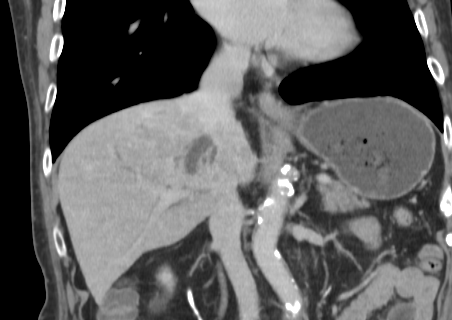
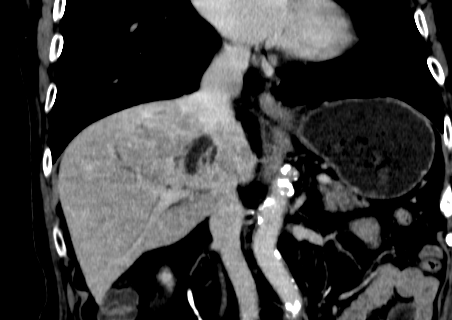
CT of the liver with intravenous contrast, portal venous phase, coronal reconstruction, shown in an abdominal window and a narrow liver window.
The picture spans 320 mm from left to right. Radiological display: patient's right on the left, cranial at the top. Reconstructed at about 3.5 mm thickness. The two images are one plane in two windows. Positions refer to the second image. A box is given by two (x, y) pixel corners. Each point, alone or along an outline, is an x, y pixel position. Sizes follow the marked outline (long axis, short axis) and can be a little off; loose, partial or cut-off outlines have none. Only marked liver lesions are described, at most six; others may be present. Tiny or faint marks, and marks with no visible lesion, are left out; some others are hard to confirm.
- Findings: A large lesion is seen mainly in the right lobe.
- Position: (195, 153).
- Impression: Large lesion mainly in the right lobe.